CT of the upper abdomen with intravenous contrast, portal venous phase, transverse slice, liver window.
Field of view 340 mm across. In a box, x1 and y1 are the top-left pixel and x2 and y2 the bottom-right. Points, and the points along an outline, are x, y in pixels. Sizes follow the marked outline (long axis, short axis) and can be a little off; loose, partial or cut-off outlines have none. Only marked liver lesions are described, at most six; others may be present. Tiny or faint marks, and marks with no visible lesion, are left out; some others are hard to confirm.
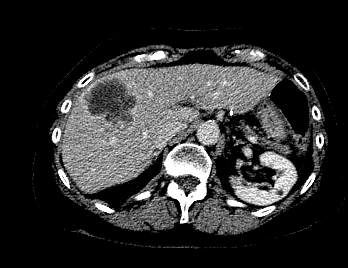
Poorly enhancing, hypoattenuating lesion mainly in the right lobe, about 51 x 40 mm. It measures about 35 HU against about 90 HU in the liver around it. Position: x1=85 y1=79 x2=135 y2=122.